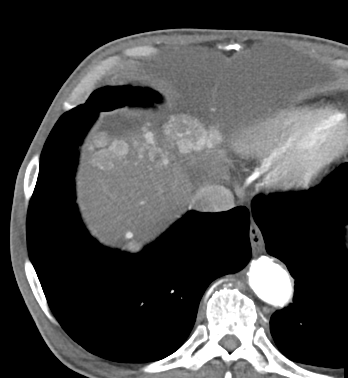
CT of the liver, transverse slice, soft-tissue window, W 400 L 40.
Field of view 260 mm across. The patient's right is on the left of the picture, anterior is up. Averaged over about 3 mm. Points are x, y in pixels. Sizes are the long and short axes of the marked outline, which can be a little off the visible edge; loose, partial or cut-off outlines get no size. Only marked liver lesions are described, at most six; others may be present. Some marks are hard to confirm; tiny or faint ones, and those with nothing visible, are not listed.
FINDINGS: There are four marked areas on this slice; they are parts of two liver lesions. (1a) Ovoid hyperattenuating part mostly in the left hepatic lobe, at (190, 137). It is larger on the slices below. (1b) Hyperattenuating part mainly in the right lobe, at (103, 153). This slice passes near its upper end. (1c) Hyperattenuating part, in the liver, at (146, 145). This slice passes near its upper end. (2) Hyperattenuating lesion, in the right hepatic lobe, at (128, 236). This slice passes near its upper end. Part 1a's attenuation is about 85 HU; the adjacent liver is about 35 HU. It is heterogeneous, ranging from about 55 to 125 HU.
Impression: Multiple liver lesions in both lobes. All are hyperattenuating to the liver.